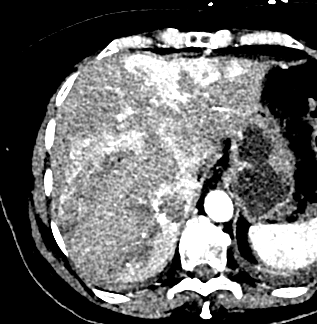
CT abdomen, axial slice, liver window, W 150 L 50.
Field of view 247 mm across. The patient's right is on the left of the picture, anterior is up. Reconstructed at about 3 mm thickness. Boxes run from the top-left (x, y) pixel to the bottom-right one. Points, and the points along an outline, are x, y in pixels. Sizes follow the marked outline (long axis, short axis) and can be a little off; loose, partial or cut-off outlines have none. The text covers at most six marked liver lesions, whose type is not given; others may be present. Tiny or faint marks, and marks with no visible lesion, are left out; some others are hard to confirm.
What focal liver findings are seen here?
A large slightly hypoattenuating lesion is seen mainly in the right lobe.
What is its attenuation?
It is hypoattenuating to the liver parenchyma by about 15 HU (70 versus 85 HU).
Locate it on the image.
Position: (124, 198).